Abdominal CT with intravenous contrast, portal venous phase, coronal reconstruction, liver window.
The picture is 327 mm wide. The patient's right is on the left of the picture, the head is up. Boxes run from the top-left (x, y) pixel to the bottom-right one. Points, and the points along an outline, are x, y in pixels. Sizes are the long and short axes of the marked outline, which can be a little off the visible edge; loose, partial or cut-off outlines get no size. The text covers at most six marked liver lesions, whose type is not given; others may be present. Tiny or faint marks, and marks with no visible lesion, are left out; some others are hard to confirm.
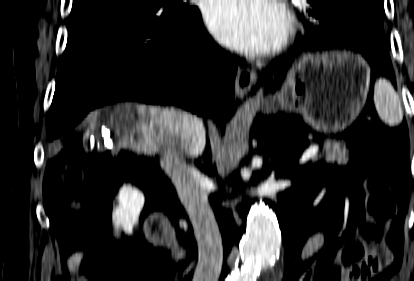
- Findings: A mass lesion is seen in the liver, subcapsular.
- Appearance: Its attenuation is heterogeneous. A markedly hyperattenuating focus of over 500 HU lies within it at (105, 132).
- Position: It lies at (123, 119).
- Impression: Mass lesion in the liver.